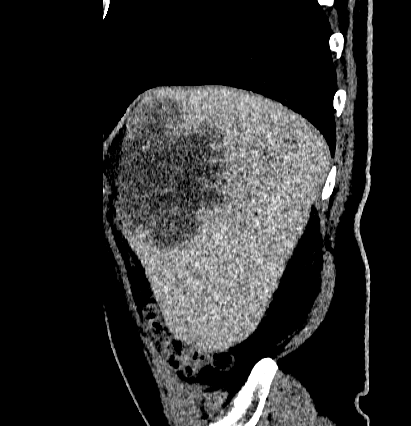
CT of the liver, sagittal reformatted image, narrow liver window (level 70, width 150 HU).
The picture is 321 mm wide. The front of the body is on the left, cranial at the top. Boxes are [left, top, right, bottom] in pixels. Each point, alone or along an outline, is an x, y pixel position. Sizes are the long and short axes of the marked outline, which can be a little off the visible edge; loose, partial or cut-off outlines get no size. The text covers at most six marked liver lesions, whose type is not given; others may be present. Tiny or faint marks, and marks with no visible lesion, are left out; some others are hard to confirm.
This plane shows a large hypoattenuating lesion in the right liver lobe. It is hypoattenuating to the liver parenchyma by about 40 HU (40 versus 80 HU). It lies at (162, 203).